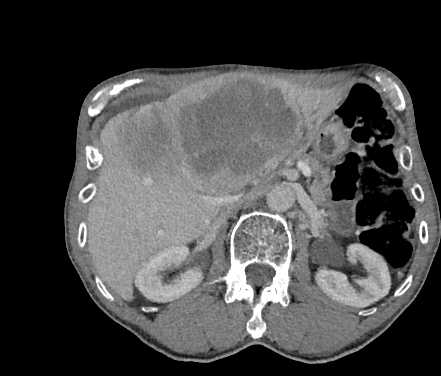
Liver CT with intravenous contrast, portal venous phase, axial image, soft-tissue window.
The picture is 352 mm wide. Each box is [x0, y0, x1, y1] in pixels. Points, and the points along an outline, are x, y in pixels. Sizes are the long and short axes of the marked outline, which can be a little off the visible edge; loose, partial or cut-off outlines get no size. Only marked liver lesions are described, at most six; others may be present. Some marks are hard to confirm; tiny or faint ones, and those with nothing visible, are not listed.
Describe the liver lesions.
Large lobulated poorly enhancing, hypoattenuating mass lesion in the liver.
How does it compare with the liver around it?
It measures about 50 HU against about 90 HU in the liver around it. It may consist of adjoining lesions.
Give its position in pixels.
Position: (233, 132).